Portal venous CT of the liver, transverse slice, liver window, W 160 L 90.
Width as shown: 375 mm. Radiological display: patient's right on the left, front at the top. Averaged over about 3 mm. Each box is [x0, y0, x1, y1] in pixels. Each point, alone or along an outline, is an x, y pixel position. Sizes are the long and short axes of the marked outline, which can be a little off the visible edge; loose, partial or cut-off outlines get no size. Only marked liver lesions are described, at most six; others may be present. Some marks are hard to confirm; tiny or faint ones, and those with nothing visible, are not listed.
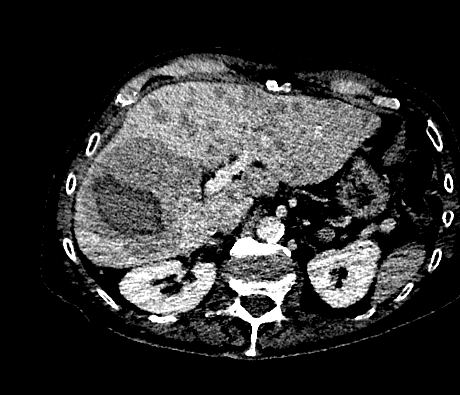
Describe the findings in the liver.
There are at least seven marked areas on this slice; they are parts of at least five liver lesions. (1) 9.9 x 9.0 cm hypoattenuating mass mostly in the right hepatic lobe, outline 134,138 161,143 199,172 198,182 190,188 188,214 170,232 173,241 148,240 154,245 149,253 137,250 145,241 99,231 88,219 83,203 83,183 90,168 120,143. (2a) Lobulated part with heterogeneous enhancement in the left liver lobe, at (258, 113). (3) 2.0 x 1.0 cm hypoattenuating lesion in the liver, outline 153,100 157,101 160,104 160,108 167,113 168,117 165,121 160,122 155,118 156,112 150,105 150,102. (4a) Hypoattenuating part, in the liver, at (185, 122). It is larger on the slices below. (2b) Hypoattenuating part, 1.0 x 0.8 cm, in the left liver lobe, outline 293,102 298,102 301,106 301,109 298,111 293,110 290,107 290,105. (4b) Hypoattenuating part in the left hepatic lobe, at (220, 91). It is larger on the slices below.
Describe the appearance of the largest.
Lesion 1 measures about 75 HU against about 110 HU in the liver around it.